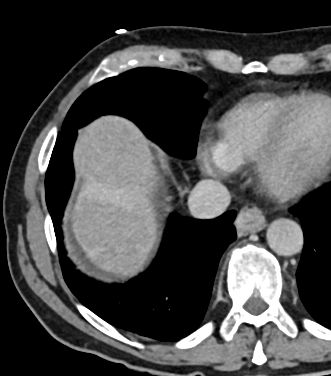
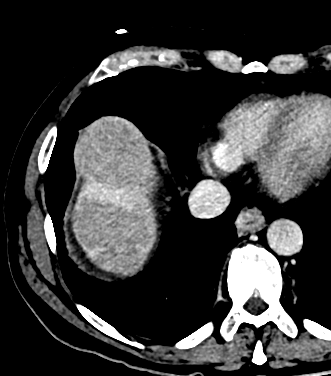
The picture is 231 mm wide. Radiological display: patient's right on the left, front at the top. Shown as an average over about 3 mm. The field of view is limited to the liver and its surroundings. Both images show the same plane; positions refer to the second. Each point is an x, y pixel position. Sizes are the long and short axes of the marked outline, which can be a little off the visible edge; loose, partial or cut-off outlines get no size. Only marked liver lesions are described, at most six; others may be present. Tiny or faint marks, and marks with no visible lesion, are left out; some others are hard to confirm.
Portal venous liver CT, axial image, soft-tissue window, then liver window.
This slice shows two marked areas that join into one lesion outside it. (1a) Round almost isoattenuating part, 64 x 54 mm, in the right hepatic lobe, at (115, 238). (1b) Round nearly isoattenuating part, 56 x 52 mm, in the right hepatic lobe, at (114, 155). Part 1a's attenuation is about 95 HU; the adjacent liver is about 100 HU.